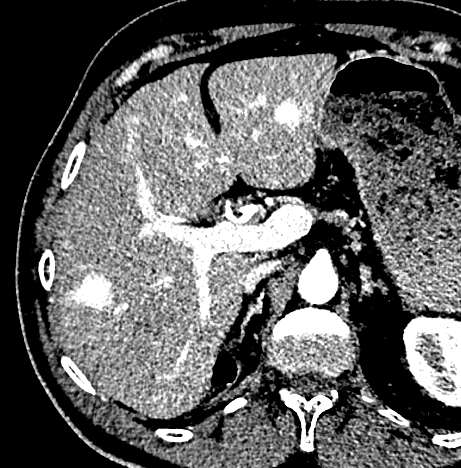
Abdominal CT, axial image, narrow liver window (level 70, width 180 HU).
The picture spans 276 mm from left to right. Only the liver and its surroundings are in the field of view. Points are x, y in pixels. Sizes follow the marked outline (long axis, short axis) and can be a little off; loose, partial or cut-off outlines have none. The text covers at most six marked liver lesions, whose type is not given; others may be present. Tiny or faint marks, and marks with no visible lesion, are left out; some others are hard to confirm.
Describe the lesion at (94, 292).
Hyperattenuating focal lesion in the right lobe, about 1.7 x 1.6 cm.
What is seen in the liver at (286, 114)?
Round markedly hyperattenuating focal lesion in the left hepatic lobe, about 1.3 x 1.1 cm.